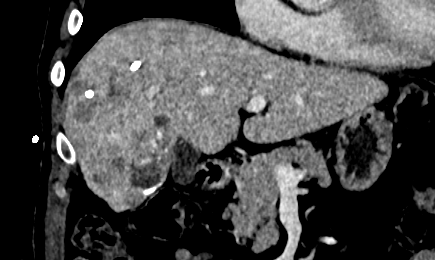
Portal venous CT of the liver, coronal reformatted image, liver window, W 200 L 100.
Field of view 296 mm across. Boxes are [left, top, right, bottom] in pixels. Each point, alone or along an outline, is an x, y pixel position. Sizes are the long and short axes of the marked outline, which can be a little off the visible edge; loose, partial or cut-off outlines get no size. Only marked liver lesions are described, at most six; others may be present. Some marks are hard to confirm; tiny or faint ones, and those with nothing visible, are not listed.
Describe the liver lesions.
This plane shows five marked areas, which belong to three liver lesions. (1a) Large hypoattenuating part, mostly in the right hepatic lobe, at (145, 166). (2a) 12 by 12 mm hypoattenuating part in the right hepatic lobe, outline 78,104 88,104 90,107 91,112 86,120 76,117 75,113. (1b) Rounded hypoattenuating, poorly enhancing part, 11 by 10 mm, in the right hepatic lobe, outline 156,116 166,116 168,119 167,126 163,130 155,126 154,119. (3) 8 mm hypoattenuating lesion in the right lobe, outline 76,81 80,82 82,85 80,90 75,90 72,87 73,82. (2b) Hypoattenuating part in the right hepatic lobe, at (114, 92). Lesion 3 is too small to characterize.
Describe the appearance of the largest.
Part 1a measures about 85 HU against about 110 HU in the liver around it. It shows heterogeneous contrast enhancement, from about 40 to 120 HU. It may consist of adjoining lesions.